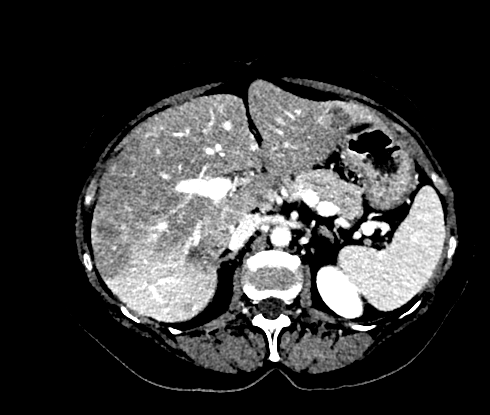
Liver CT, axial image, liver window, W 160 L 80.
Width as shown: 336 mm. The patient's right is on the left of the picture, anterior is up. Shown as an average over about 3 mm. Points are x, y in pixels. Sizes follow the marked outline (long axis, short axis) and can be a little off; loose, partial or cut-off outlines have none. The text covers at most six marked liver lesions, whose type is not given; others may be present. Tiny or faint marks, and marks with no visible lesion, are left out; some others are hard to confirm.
{"findings": "This slice shows four marked liver lesions. (1) Hypoattenuating mass lesion mainly in the right lobe, at (203, 257). (2) Ovoid mildly hypoattenuating lesion, 20 x 14 mm, in the right lobe, posteriorly, at (112, 263). (3) 17 x 14 mm hypoattenuating focal lesion in the right lobe, at (106, 229). (4) Hypoattenuating focal lesion in the left hepatic lobe, at (337, 115).", "appearance": "Lesion 1's attenuation is about 85 HU; the adjacent liver is about 110 HU. It is heterogeneous, ranging from about 50 to 110 HU.", "impression": "Four liver lesions in both lobes on this slice. All are hypoattenuating to the liver."}